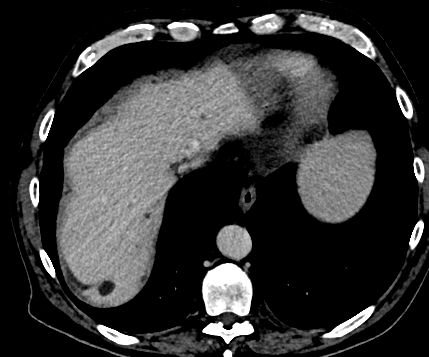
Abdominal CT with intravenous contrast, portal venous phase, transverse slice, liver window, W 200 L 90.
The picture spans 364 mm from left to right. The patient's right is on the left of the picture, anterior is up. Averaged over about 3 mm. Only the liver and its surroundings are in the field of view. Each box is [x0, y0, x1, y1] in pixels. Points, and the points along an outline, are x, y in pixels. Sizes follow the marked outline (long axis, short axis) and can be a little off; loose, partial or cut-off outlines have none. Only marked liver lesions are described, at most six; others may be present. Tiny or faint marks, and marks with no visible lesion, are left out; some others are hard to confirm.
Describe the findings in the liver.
At least three marked liver lesions are seen on this slice. (1) Hypoattenuating lesion, 14 by 12 mm, in the right liver lobe, toward the back, outline 106,280 111,281 114,286 108,294 103,295 99,291 99,286 103,281. (2) 6 mm hypoattenuating lesion in the right hepatic lobe, within [144, 212, 150, 218]. (3) 4 mm hypoattenuating lesion in the left liver lobe, outline 201,115 203,115 204,118 202,118. Lesions 2 and 3 are too small to characterize.
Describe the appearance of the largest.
Lesion 1's attenuation is about 10 HU; the adjacent liver is about 105 HU. It is well defined.